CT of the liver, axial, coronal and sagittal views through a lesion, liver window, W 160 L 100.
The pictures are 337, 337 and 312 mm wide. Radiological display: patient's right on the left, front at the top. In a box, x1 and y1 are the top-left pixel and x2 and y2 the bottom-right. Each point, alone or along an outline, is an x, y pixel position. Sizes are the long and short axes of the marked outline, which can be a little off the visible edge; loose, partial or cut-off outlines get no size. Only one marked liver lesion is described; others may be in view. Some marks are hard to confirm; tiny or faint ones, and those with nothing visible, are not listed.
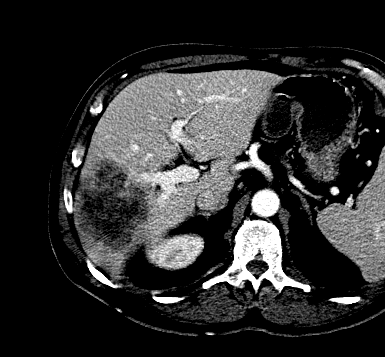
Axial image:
Hypoattenuating lesion in the right liver lobe, about 81 by 64 mm. Its attenuation is about 50 HU; the adjacent liver is about 105 HU. Location on the image: x1=77 y1=159 x2=148 y2=250.
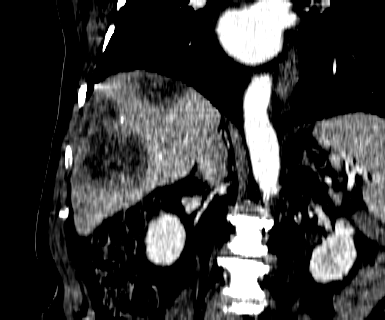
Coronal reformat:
88 by 70 mm. Position: x1=73 y1=94 x2=148 y2=190.
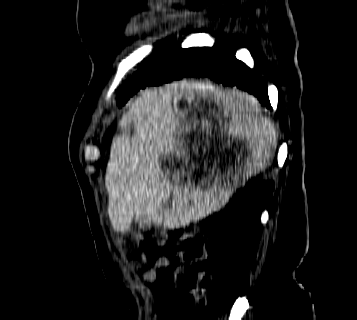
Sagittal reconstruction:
91 by 77 mm overall. Its bounding box is x1=159 y1=94 x2=251 y2=190.
Impression: The lesion spans 67 mm transverse, 84 mm anteroposterior and 95 mm craniocaudal, volume about 180 mL.